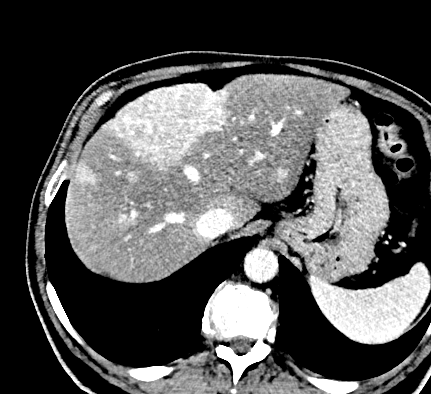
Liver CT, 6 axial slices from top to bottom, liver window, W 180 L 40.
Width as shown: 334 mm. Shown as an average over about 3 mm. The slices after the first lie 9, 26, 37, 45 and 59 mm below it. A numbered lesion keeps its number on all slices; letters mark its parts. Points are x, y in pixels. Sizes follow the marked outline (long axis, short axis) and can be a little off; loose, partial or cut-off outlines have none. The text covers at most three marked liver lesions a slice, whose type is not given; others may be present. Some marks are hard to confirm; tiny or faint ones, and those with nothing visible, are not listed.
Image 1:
This slice shows at least two marked liver lesions. (1) Lesion, in the liver, at (163, 128). (2) Hyperattenuating lesion, in the left lobe, at (281, 174). This slice passes near its upper end.
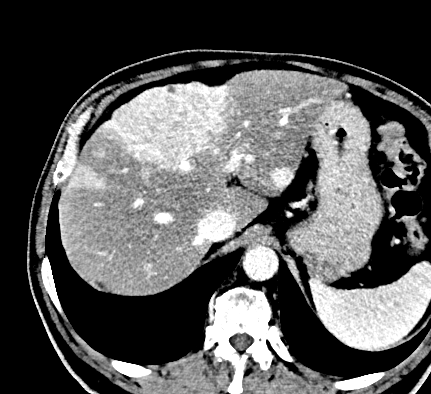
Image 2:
At least three marked liver lesions are seen on this slice. (1) Mass lesion, in the liver, at (163, 130). (2) Rounded hyperattenuating lesion, 1.7 x 1.6 cm, in the left hepatic lobe, subcapsular, at (281, 177). (3) Lesion, 0.7 cm, in the left hepatic lobe, abutting the liver capsule, at (171, 89). At this size, lesion 3 is too small to characterize.
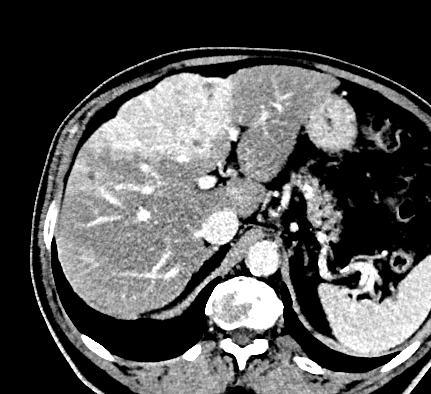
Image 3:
This slice shows at least two marked liver lesions. (1) Lobulated mass in the liver, at (146, 132). (4) 0.7 x 0.5 cm lesion in the left liver lobe, at (197, 143). At this size, lesion 4 is too small to characterize. Lesion 1 may consist of adjoining lesions.
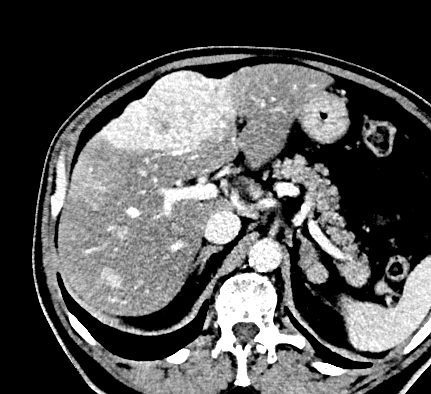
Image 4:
At least three marked liver lesions are seen on this slice. (1) Hyperattenuating lesion, mainly in the left lobe, subcapsular, at (181, 100). (5) Hyperattenuating lesion, 1.7 x 0.8 cm, in the right hepatic lobe, toward the back, at (114, 280). (6) Hyperattenuating focal lesion, 0.8 cm, in the right liver lobe, at (123, 232).
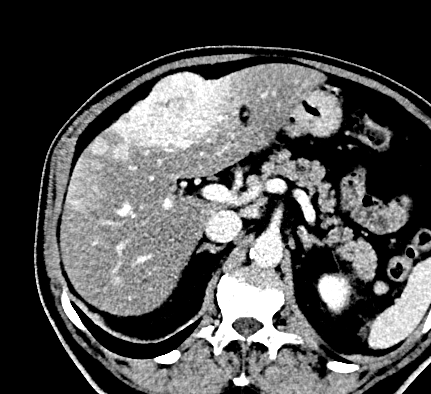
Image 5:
Two marked liver lesions are seen on this slice. (1) Hyperattenuating lesion, mostly in the left hepatic lobe, subcapsular, at (182, 101). (7) Hyperattenuating lesion, in the right lobe, anteriorly, at (97, 147).
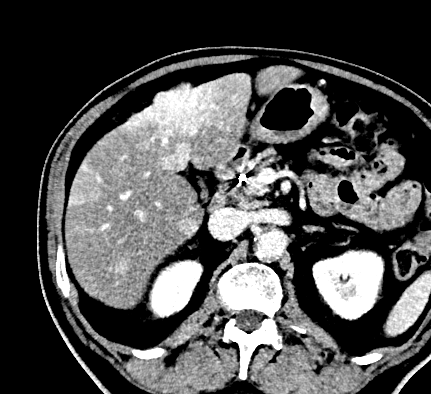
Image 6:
Three focal liver lesions are marked on this slice. (1) Lesion, in the liver, subcapsular, at (179, 105). (8) Hyperattenuating focal lesion in the right hepatic lobe, subcapsular, at (187, 227). (9) Hyperattenuating focal lesion in the right liver lobe, posteriorly, at (120, 270). Lesion 1 may consist of adjoining lesions.
Summary: More than 15 liver lesions are marked in the scan in both lobes.